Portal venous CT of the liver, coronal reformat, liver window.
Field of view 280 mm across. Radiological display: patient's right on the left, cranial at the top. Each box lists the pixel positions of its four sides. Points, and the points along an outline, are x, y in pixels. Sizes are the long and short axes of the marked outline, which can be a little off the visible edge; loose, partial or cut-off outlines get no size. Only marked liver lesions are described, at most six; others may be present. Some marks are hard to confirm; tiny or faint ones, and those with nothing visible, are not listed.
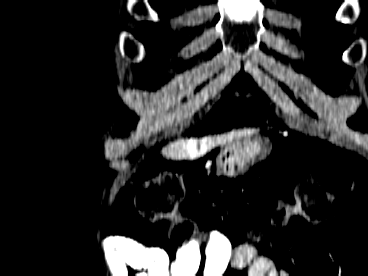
- Findings: Rounded lesion in the left hepatic lobe, subcapsular, about 15 x 14 mm.
- Position: (191, 139) (198, 139) (199, 142) (203, 142) (204, 144) (203, 151) (201, 152) (201, 154) (198, 154) (197, 157) (190, 157) (186, 149) (186, 144) (187, 142) (190, 142).
- Impression: Rounded lesion in the left hepatic lobe, up to 1.5 cm here.